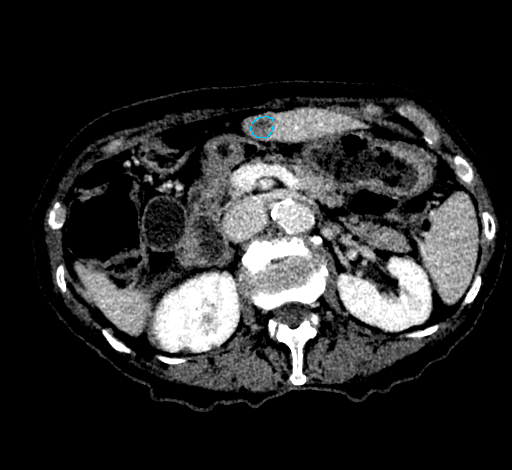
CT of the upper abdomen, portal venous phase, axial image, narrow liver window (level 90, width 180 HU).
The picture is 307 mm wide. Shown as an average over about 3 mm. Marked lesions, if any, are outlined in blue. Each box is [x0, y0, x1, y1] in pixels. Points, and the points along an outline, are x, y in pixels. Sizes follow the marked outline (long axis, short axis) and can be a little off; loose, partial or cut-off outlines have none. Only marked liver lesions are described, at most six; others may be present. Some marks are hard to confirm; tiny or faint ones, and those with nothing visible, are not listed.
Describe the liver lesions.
A hypoattenuating focal lesion is seen in the left hepatic lobe; it measures about 14 x 12 mm on this slice.
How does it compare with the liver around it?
It measures about 70 HU against about 120 HU in the liver around it.